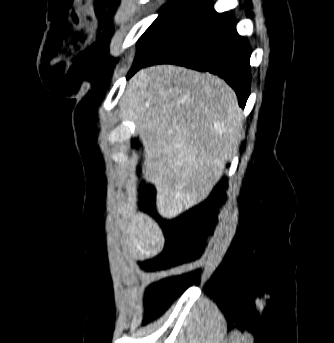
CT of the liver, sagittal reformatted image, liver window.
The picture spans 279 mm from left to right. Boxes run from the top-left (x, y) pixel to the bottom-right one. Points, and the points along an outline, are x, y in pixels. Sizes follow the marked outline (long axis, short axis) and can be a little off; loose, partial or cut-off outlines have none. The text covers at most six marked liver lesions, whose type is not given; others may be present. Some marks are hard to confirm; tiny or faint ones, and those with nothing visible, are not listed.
Description: There is a hyperattenuating lesion in the right liver lobe, measuring about 0.9 cm. It is too small to characterize. It lies within (214, 122) to (223, 132).
Impression: Hyperattenuating lesion in the right liver lobe, 9 mm on this plane.